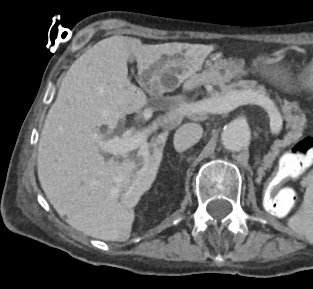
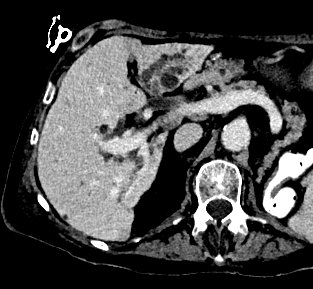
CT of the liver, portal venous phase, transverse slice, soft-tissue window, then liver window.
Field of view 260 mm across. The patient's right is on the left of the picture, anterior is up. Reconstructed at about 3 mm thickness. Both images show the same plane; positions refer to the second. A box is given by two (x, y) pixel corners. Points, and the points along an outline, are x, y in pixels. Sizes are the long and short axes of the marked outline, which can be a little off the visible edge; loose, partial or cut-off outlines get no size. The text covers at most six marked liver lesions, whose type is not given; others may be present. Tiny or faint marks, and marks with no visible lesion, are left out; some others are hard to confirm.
- Findings: Three marked liver lesions are seen on this slice. (1) Hypoattenuating lesion in the liver, at (164, 70). (2) 0.7 cm hypoattenuating focal lesion in the right liver lobe, outline (102, 125) (107, 126) (107, 129) (104, 132) (100, 130) (100, 127). (3) 0.3 cm hypoattenuating focal lesion in the right liver lobe, toward the back, within (64, 215)-(66, 218). At this size, lesions 2 and 3 are too small to characterize.
- Appearance: Lesion 1 is hypoattenuating to the liver parenchyma by about 45 HU (45 versus 90 HU). It enhances only in part, measuring from about 10 to 80 HU.
- Impression: Three liver lesions on this slice. All are hypoattenuating to the liver.